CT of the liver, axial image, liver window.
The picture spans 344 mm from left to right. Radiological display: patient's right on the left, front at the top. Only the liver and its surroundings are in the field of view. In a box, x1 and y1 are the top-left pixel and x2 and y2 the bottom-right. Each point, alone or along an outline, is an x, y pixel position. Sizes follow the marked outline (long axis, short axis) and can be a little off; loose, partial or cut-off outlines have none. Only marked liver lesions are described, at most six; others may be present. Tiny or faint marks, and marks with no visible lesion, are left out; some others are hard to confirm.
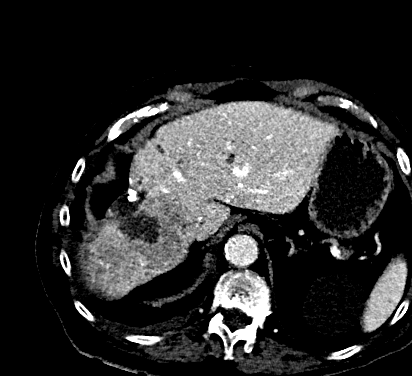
{"findings": "Two marked liver lesions are seen on this slice. (1) Oval hypoattenuating mass lesion, 37 by 26 mm, in the liver, outline 140,211 145,212 157,220 159,226 158,237 155,242 150,243 140,239 131,239 123,234 119,228 119,217 121,215 132,214. (2) 5 mm hypoattenuating focal lesion in the liver, within x1=157 y1=145 x2=161 y2=150. At this size, lesion 2 is too small to characterize.", "appearance": "Lesion 1 is hypoattenuating to the liver parenchyma by about 75 HU (50 versus 125 HU).", "impression": "Multiple liver lesions, up to 3.7 cm here."}